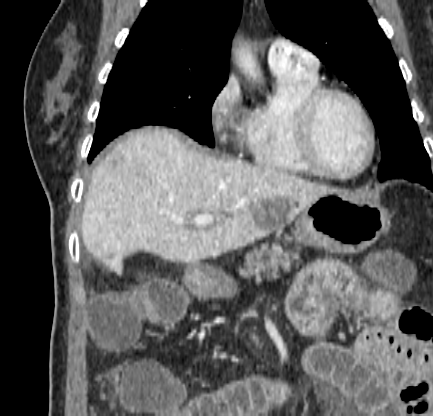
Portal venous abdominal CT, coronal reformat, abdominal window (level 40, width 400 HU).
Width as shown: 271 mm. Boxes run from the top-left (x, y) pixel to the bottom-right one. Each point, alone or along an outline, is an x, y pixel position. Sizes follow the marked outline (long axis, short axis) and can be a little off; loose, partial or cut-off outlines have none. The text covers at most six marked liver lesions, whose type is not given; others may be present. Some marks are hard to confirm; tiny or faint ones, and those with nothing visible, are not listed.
Description: This plane shows two marked liver lesions. (1) Hypoattenuating focal lesion, 28 by 23 mm, in the left lobe, subcapsular, outline 275,195 280,195 281,198 289,198 289,201 293,202 291,217 288,223 281,229 276,229 275,233 263,233 262,229 255,226 252,211 254,205 260,202 261,198 274,198. (2) Hypoattenuating focal lesion, 7 by 5 mm, in the right liver lobe, outline 108,253 114,253 114,258 112,258 111,261 107,261 106,256. At this size, lesion 2 is too small to characterize. Lesion 1 measures about 45 HU against about 125 HU in the liver around it. It is partially enhancing, ranging from about 20 to 75 HU. Its margin is well defined.
Conclusion: Multiple liver lesions in both lobes, up to 2.8 cm here.